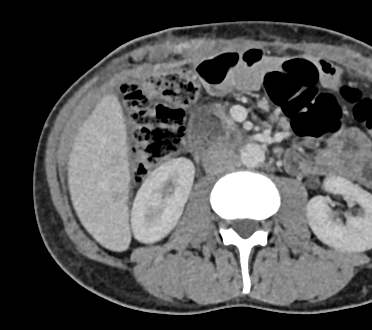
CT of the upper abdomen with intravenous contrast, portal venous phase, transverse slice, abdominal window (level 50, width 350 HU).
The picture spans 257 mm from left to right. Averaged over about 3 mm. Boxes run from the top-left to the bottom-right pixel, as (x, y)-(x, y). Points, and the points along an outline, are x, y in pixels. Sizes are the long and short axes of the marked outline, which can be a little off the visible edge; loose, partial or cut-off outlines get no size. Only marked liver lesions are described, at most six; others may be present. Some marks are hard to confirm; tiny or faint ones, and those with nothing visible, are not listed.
- Findings: Hypoattenuating lesion in the right liver lobe, about 8 mm. At this size it is too small to characterize.
- Position: Its outline runs through (115, 192) (118, 192) (122, 195) (117, 201) (114, 201) (112, 198) (112, 195).
- Impression: Hypoattenuating lesion, 8 mm, in the right liver lobe.